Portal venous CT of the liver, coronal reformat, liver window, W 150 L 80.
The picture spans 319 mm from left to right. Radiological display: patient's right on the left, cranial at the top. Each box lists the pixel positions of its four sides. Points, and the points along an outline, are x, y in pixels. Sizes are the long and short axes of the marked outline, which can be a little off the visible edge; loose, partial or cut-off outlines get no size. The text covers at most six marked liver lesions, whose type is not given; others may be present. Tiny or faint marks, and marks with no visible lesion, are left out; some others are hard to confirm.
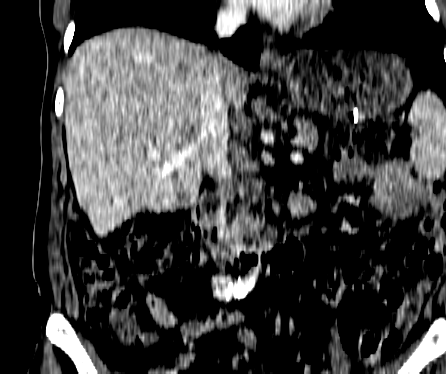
- Findings: Three focal liver lesions are marked on this plane. (1) Hypoattenuating focal lesion, 1.2 x 1.0 cm, in the liver, outline (183, 126) (193, 126) (194, 129) (193, 139) (189, 139) (188, 142) (186, 142) (185, 139) (182, 139) (181, 133). (2) Rounded hypoattenuating lesion, 1.0 x 0.8 cm, in the right lobe, outline (177, 192) (186, 192) (186, 195) (188, 196) (187, 202) (178, 202) (178, 199) (176, 198). (3) 0.8 x 0.6 cm hypoattenuating focal lesion in the right hepatic lobe, outline (179, 66) (186, 66) (185, 76) (183, 76) (183, 73) (180, 72). At this size, lesion 3 is too small to characterize.
- Appearance: Lesion 1 is hypoattenuating to the liver parenchyma by about 35 HU (70 versus 105 HU).
- Impression: Multiple liver lesions, up to 1.2 cm here. All are hypoattenuating to the liver.